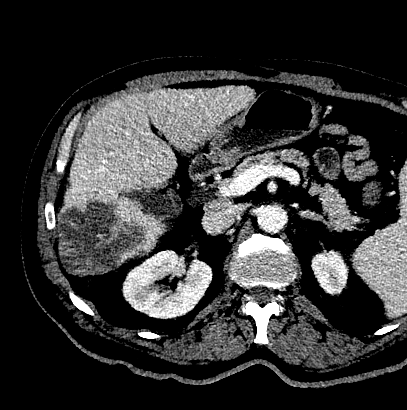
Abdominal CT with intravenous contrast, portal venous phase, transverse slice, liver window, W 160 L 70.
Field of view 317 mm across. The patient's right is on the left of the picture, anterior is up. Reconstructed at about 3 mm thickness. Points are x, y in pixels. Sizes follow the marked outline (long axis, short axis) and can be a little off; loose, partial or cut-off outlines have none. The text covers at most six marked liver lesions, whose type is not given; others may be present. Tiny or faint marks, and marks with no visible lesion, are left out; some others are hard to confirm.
On this image: A hypoattenuating, poorly enhancing mass is seen in the right liver lobe, subcapsular; it measures about 7.2 x 5.8 cm on this slice. It measures about 40 HU against about 95 HU in the liver around it.
Impression: Hypoattenuating, poorly enhancing mass in the right liver lobe, 7.2 cm on this slice.